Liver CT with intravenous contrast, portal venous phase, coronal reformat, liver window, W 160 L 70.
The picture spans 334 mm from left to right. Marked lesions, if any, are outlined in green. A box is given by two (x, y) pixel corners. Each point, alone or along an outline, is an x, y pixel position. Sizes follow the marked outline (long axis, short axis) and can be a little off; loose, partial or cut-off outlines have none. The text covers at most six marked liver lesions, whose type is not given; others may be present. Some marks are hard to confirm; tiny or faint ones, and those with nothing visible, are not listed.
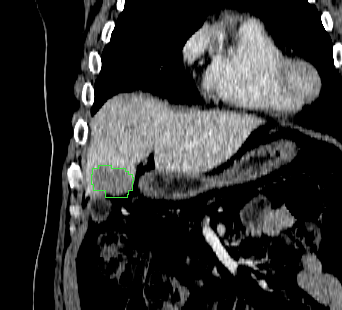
Findings: There is a hypoattenuating mass in the right hepatic lobe, abutting the liver capsule, measuring about 4.2 x 3.0 cm. Its attenuation is about 65 HU; the adjacent liver is about 95 HU.
Impression: Hypoattenuating mass in the right hepatic lobe, up to 4.2 cm here.